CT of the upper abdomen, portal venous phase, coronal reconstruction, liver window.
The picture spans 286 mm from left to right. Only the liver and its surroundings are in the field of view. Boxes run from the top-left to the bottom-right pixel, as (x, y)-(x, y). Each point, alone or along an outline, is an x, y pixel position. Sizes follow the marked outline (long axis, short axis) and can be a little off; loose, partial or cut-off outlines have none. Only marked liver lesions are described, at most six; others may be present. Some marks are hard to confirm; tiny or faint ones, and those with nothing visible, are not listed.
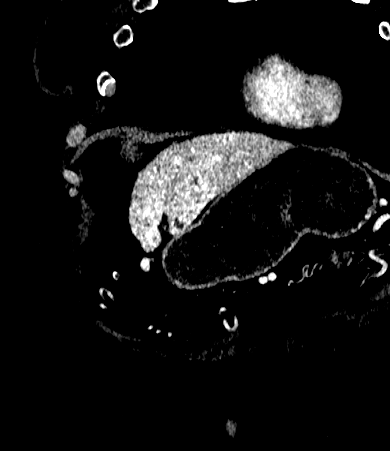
This plane shows two marked liver lesions. (1) Hypoattenuating lesion, in the liver, at (144, 223). This plane passes near its edge. (2) Hypoattenuating lesion, 9 by 6 mm, in the liver, outline (174, 220) (184, 220) (184, 226) (174, 226). Lesion 2 is too small to characterize.